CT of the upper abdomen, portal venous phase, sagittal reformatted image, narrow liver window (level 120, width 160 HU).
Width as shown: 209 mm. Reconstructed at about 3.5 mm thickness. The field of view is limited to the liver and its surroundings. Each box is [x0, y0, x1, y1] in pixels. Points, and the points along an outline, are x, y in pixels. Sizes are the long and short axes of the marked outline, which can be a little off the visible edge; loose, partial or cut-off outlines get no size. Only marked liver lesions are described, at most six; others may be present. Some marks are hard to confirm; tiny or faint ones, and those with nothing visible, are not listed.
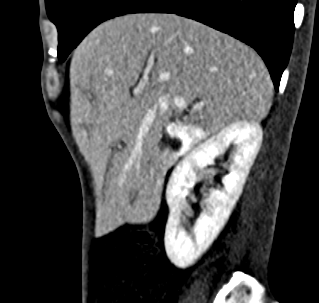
There is a heterogeneous focal lesion in the right lobe. It lies at (183, 137).